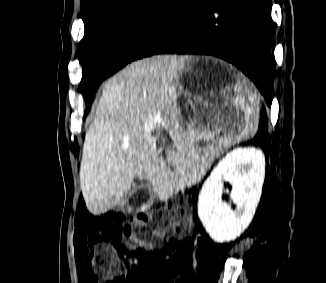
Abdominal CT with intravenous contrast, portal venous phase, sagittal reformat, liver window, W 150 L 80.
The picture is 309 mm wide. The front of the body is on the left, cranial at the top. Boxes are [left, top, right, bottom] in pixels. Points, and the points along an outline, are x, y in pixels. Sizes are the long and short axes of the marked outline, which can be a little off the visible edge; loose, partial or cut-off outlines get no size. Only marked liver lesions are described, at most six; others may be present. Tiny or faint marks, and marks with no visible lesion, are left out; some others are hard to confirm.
Findings: This plane shows a hypoattenuating mass in the right liver lobe, subcapsular, about 89 by 63 mm. Its attenuation is about 55 HU; the adjacent liver is about 95 HU. It enhances only in part, measuring from about 25 to 80 HU. Outline: 194,55 215,57 232,65 236,72 233,102 244,114 244,124 240,134 220,136 207,147 200,147 200,134 194,130 184,130 179,124 178,93 174,88 174,82 187,59.
IMPRESSION: Hypoattenuating mass in the right liver lobe, 8.9 cm on this plane.